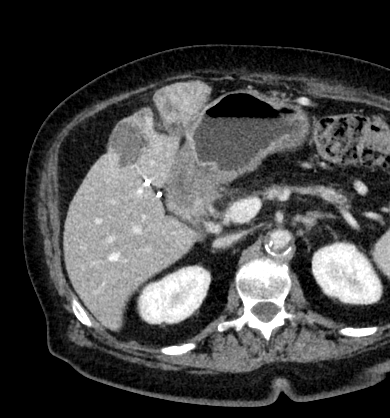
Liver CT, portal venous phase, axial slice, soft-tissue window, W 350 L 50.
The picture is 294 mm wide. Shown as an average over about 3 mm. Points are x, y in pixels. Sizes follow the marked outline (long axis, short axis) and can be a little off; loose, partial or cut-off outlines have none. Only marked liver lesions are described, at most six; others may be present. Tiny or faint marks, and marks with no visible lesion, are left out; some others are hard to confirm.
There is a round poorly enhancing, hypoattenuating lesion in the right lobe, toward the front, subcapsular, measuring about 3.5 x 3.0 cm. It measures about 50 HU against about 120 HU in the liver around it. It is well defined.